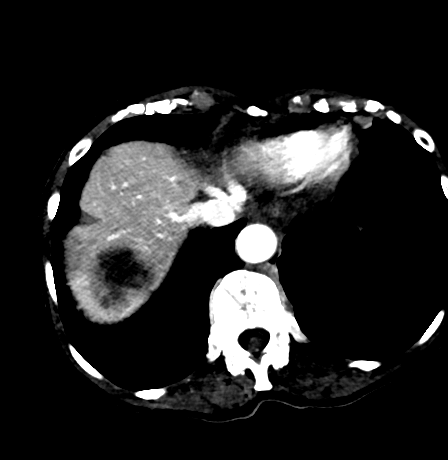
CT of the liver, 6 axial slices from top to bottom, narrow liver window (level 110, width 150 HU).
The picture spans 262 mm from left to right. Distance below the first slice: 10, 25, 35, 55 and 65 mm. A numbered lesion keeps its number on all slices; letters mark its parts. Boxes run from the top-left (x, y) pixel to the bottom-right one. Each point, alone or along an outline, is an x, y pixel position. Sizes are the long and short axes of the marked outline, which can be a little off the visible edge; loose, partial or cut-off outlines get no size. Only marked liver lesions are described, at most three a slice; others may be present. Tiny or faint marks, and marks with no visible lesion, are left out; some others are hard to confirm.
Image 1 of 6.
(1) There is a hypoattenuating lesion in the right hepatic lobe, measuring about 38 x 36 mm. Its attenuation is about 55 HU; the adjacent liver is about 125 HU. Its attenuation is heterogeneous, from about 30 to 100 HU. Position: (92, 247) to (153, 307).
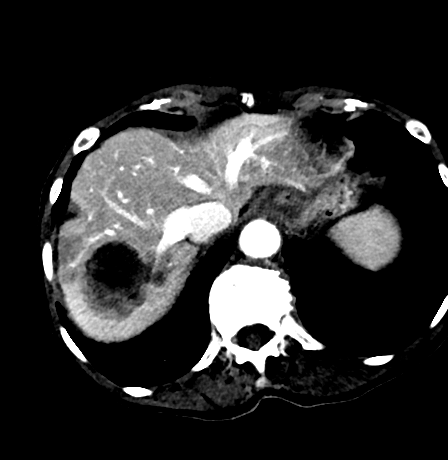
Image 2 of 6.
(1) Hypoattenuating mass in the right liver lobe, about 52 x 45 mm. It measures about 50 HU against about 130 HU in the liver around it. Its attenuation is heterogeneous. Its bounding box is (82, 242) to (168, 317).
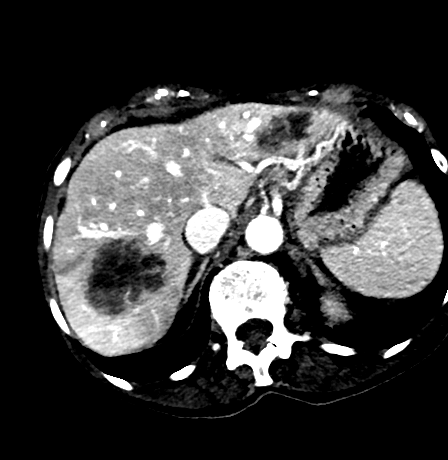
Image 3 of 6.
This slice shows two marked liver lesions. (1) Hypoattenuating lesion, 51 x 40 mm, in the right lobe, within (85, 239) to (167, 315). (2) 35 x 20 mm ovoid hypoattenuating lesion in the left liver lobe, within (256, 111) to (310, 154). Lesion 1 is hypoattenuating to the liver parenchyma by about 80 HU (60 versus 140 HU). It is heterogeneous, ranging from about 35 to 100 HU.
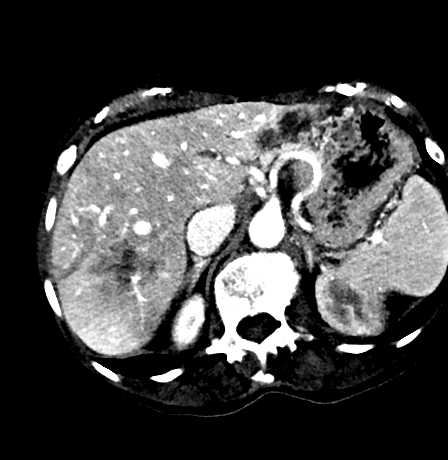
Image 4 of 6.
Two focal liver lesions are marked on this slice. (1) Lobulated hypoattenuating mass lesion in the right hepatic lobe, at (124, 265). It is larger on the slices above. (2) Hypoattenuating lesion, 35 x 17 mm, in the left liver lobe, within (257, 110) to (310, 150). Lesion 1 is hypoattenuating to the liver parenchyma by about 40 HU (90 versus 130 HU). It is heterogeneous, ranging from about 60 to 115 HU.
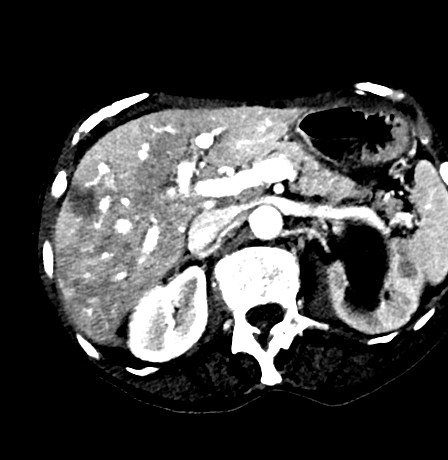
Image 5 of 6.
(3) There is a rounded hypoattenuating lesion in the right lobe, measuring about 21 x 18 mm. Its attenuation is about 80 HU; the adjacent liver is about 130 HU. Its bounding box is (68, 187) to (99, 218).
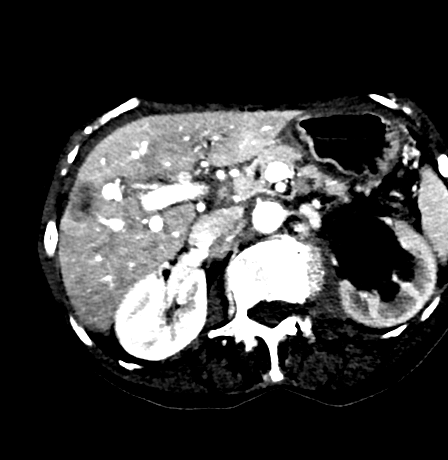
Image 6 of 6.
(3) An oval hypoattenuating focal lesion is seen in the right hepatic lobe; it measures about 23 x 17 mm on this slice. It measures about 95 HU against about 140 HU in the liver around it. Its bounding box is (69, 183) to (99, 220).
IMPRESSION: Three liver lesions are marked in the scan in both lobes.